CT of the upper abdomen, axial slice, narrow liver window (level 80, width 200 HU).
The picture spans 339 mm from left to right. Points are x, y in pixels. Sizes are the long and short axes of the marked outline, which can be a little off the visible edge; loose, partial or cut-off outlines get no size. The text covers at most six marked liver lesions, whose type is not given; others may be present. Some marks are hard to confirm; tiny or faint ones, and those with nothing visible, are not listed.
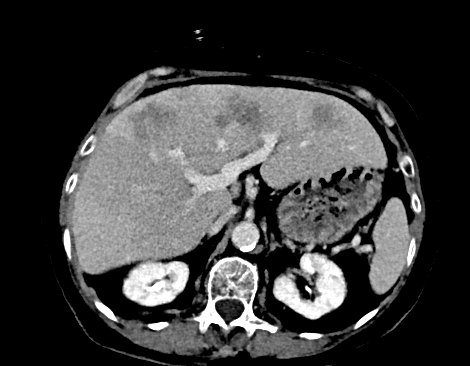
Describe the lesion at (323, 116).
Hypoattenuating lesion in the left lobe. This slice passes near its lower end. It measures about 80 HU against about 105 HU in the liver around it.
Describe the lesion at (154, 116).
Hypoattenuating mass lesion in the liver. This slice passes near its upper end. It is hypoattenuating to the liver parenchyma by about 25 HU (80 versus 105 HU).
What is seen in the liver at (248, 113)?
Hypoattenuating lesion in the left liver lobe. This slice passes near its lower end. It measures about 75 HU against about 105 HU in the liver around it. Its outline is notched, as when neighboring lesions touch.